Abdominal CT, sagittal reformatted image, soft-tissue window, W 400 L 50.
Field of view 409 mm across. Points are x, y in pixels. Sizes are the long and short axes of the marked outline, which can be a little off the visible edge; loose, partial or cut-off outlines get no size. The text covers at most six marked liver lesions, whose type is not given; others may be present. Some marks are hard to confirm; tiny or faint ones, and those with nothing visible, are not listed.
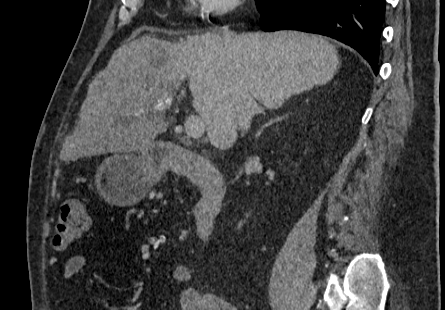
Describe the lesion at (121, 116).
Lesion in the left liver lobe.
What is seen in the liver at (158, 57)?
Oval focal lesion in the liver, about 25 x 19 mm.